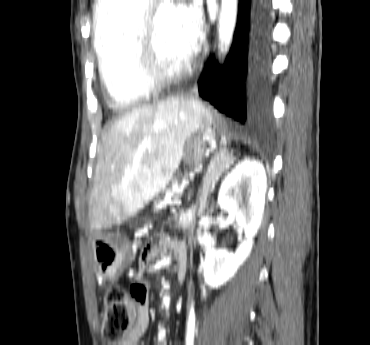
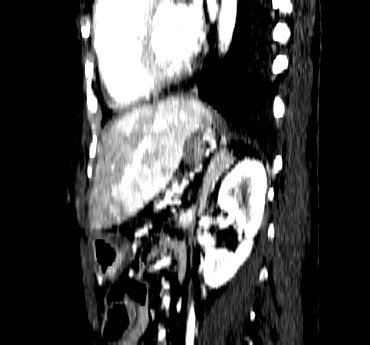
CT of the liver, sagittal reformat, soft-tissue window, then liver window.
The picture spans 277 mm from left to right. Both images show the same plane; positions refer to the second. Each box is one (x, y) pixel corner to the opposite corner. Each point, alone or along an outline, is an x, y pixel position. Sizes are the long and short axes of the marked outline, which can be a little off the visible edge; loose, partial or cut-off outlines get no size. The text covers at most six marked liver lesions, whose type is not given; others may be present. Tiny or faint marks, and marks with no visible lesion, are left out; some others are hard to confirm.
This plane shows at least two marked liver lesions. (1) Hyperattenuating mass lesion mostly in the left hepatic lobe, at (137, 178). (2) Hyperattenuating lesion in the left liver lobe, at (124, 125). Lesion 1 measures about 210 HU against about 165 HU in the liver around it. Its attenuation is heterogeneous, from about 165 to 240 HU. It may consist of adjoining lesions.